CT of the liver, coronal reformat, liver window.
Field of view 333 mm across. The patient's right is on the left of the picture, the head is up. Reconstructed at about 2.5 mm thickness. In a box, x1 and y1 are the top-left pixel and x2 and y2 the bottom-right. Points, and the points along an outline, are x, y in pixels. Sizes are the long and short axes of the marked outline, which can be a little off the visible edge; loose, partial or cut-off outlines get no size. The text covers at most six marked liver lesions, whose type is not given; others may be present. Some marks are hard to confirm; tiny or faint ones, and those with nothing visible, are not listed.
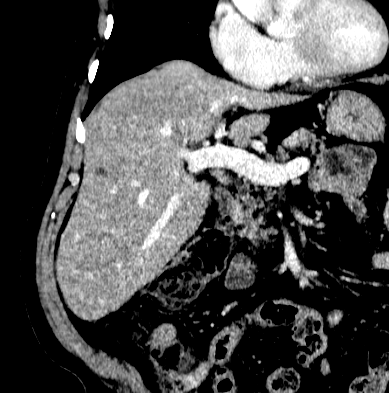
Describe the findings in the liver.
This plane shows a hypoattenuating lesion in the right hepatic lobe, about 11 x 8 mm.
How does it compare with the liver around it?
It is hypoattenuating to the liver parenchyma by about 40 HU (25 versus 65 HU).
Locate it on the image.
Location on the image: x1=96 y1=167 x2=106 y2=176.